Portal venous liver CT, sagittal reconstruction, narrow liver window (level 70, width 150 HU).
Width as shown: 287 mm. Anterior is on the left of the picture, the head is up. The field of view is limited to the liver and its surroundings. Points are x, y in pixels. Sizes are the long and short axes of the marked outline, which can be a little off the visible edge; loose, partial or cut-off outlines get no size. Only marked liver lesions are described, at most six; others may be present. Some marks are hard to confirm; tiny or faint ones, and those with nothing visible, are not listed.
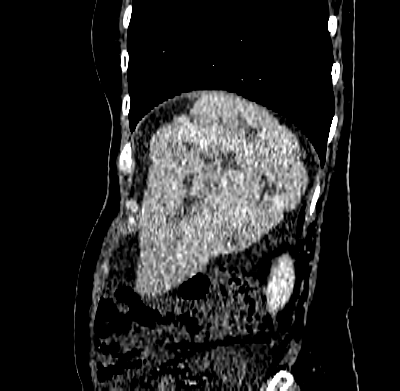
- Findings: This plane shows at least three marked areas, which belong to at least two liver lesions. (1a) Hypoattenuating part, in the right lobe, at (185, 150). (1b) Hypoattenuating part, in the right liver lobe, at (199, 201). (2) Hypoattenuating, poorly enhancing focal lesion in the right lobe, at (250, 133).
- Impression: Multiple liver lesions in the right lobe. All are hypoattenuating to the liver.